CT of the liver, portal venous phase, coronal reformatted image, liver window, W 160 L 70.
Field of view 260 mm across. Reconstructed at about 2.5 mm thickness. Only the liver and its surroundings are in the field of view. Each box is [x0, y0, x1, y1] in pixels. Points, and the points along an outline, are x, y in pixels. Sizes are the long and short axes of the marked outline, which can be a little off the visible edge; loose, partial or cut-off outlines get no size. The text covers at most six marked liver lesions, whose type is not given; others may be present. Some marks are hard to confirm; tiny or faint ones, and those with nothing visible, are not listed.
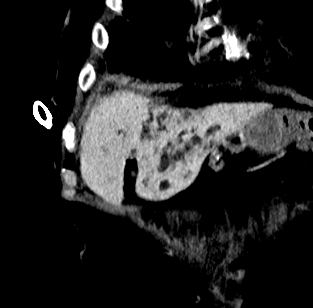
FINDINGS: There is a hypoattenuating lesion in the liver. It lies at (170, 155).
Impression: Hypoattenuating lesion in the liver.